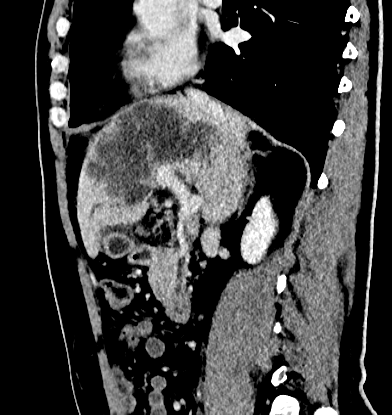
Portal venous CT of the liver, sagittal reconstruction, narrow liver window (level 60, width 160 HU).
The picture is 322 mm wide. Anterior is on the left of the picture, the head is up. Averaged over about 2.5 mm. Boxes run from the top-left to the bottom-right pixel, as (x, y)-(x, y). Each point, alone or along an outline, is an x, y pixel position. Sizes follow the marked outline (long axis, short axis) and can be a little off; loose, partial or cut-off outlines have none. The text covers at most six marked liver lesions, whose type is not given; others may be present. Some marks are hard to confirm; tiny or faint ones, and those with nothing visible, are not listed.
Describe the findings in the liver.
A lobulated hypoattenuating lesion is seen in the liver; it measures about 11.2 x 7.2 cm overall on this plane.
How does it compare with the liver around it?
Its attenuation is about 30 HU; the adjacent liver is about 85 HU. It may consist of adjoining lesions.
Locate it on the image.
It lies within (87, 101)-(217, 205).